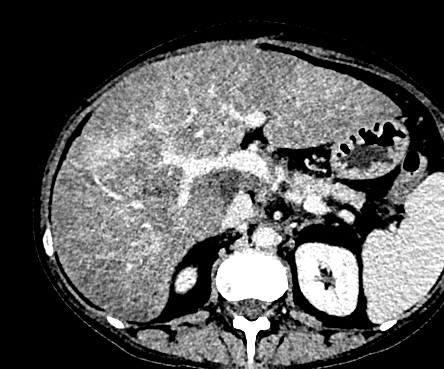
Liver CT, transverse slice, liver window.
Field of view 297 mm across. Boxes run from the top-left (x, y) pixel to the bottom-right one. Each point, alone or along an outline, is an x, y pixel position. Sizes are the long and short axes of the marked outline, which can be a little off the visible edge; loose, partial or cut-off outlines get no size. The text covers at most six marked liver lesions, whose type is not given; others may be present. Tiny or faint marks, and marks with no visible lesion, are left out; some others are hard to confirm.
This slice shows at least four marked areas, which belong to at least two liver lesions. (1a) Large slightly hypoattenuating part, mainly in the right lobe, at (142, 174). (1b) Faintly hypoattenuating part in the right liver lobe, toward the back, subcapsular, at (100, 288). (1c) Hypoattenuating part in the liver, at (221, 187). (2) Slightly hypoattenuating lesion in the right hepatic lobe, toward the front, at (100, 125). It is larger on the slices above. Part 1a is hypoattenuating to the liver parenchyma by about 15 HU (45 versus 60 HU). Its outline is notched, as when neighboring lesions touch.